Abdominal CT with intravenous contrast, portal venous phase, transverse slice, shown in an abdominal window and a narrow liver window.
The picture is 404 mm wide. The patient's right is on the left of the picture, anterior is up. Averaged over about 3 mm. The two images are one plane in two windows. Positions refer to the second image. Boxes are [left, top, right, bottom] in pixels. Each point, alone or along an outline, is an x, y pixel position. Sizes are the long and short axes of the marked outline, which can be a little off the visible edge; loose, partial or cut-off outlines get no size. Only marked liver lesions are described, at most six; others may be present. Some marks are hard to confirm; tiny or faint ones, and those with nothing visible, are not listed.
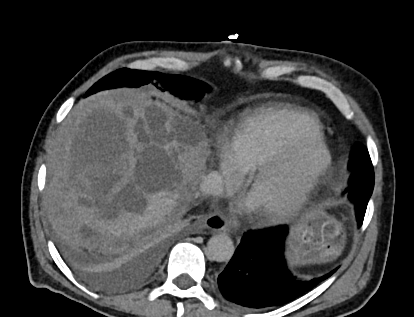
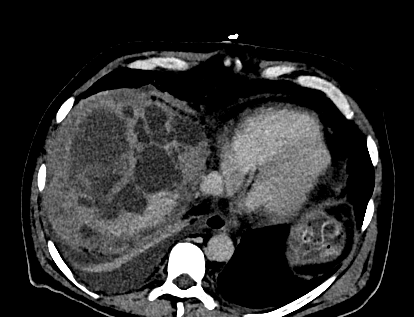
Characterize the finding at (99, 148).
Large hypoattenuating lesion in the liver. It is larger on the slices below. It measures about 25 HU against about 55 HU in the liver around it. It may consist of adjoining lesions.
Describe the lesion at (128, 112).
Rounded hypoattenuating focal lesion in the liver. It is larger on the slices below. It is hypoattenuating to the liver parenchyma by about 30 HU (20 versus 50 HU).
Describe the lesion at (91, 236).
Ovoid hypoattenuating lesion in the right lobe, posteriorly. This slice passes near its upper end. It is hypoattenuating to the liver parenchyma by about 30 HU (25 versus 55 HU).